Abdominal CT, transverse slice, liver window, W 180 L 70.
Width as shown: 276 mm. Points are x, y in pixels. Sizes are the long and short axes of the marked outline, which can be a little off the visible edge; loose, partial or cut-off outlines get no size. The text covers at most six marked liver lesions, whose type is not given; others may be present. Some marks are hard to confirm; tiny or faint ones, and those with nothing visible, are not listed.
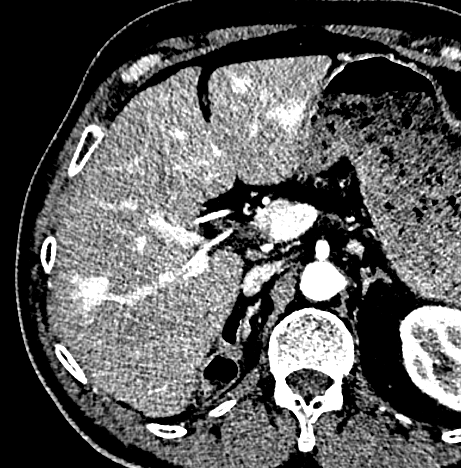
{"findings": "Three marked liver lesions are seen on this slice. (1) Hyperattenuating lesion, in the right lobe, at (91, 289). It is larger on the slices above. (2) Hyperattenuating lesion, in the left liver lobe, at (290, 117). (3) 8 mm hyperattenuating lesion in the left lobe, at (241, 86). Lesion 3 is too small to characterize.", "impression": "Multiple liver lesions in both lobes. All are hyperattenuating to the liver."}